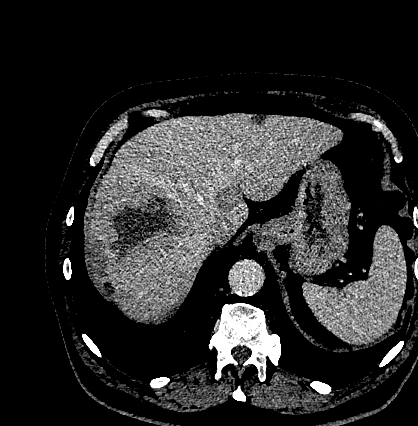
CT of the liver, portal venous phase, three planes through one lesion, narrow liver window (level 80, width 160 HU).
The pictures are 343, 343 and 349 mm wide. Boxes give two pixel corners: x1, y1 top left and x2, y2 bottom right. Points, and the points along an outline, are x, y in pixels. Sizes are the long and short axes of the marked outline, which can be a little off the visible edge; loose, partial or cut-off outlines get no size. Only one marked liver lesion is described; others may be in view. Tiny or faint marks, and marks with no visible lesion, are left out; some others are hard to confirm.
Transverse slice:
There is a hypoattenuating focal lesion in the left hepatic lobe, subcapsular, measuring about 12 by 9 mm. Its attenuation is about 30 HU; the adjacent liver is about 90 HU. It is well circumscribed. Its edge follows 255,114 262,114 265,117 263,123 256,124 252,121 251,117.
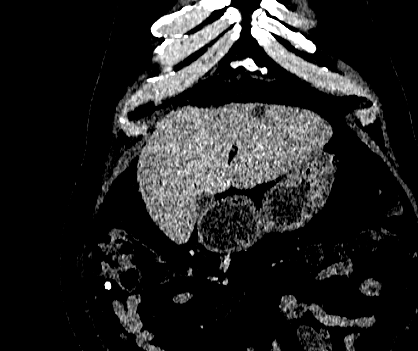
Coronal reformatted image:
12 by 11 mm. Its outline runs through 257,105 263,106 265,112 263,117 259,118 251,114 253,108.
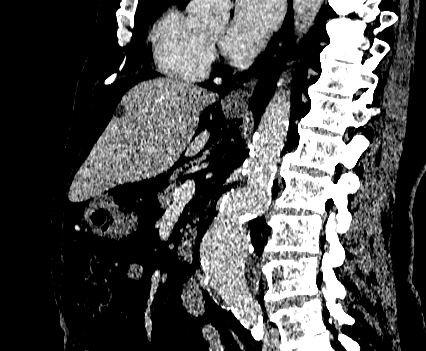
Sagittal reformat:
12 by 10 mm. Its outline runs through 119,105 122,105 124,107 124,115 120,118 114,116 115,107.
IMPRESSION: The lesion spans 12 mm transverse, 9 mm anteroposterior and 12 mm craniocaudal, volume about 0.69 mL.